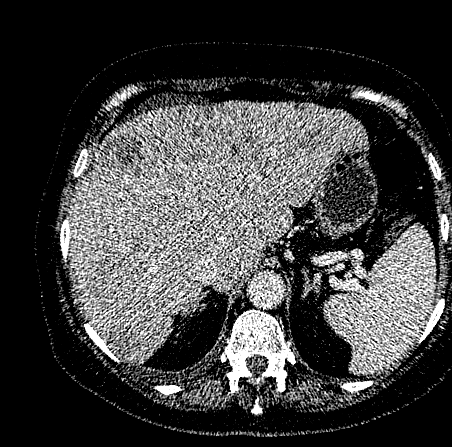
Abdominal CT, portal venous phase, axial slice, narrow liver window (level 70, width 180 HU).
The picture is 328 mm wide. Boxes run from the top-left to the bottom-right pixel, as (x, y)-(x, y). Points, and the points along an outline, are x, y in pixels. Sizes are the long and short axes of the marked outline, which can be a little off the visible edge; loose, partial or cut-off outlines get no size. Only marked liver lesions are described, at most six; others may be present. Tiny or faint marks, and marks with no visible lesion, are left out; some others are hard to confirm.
Description: There is a hypoattenuating mass mainly in the right lobe. This slice passes near its upper end. It is hypoattenuating to the liver parenchyma by about 20 HU (65 versus 85 HU). It lies at (123, 155).
Conclusion: Hypoattenuating mass mainly in the right lobe.